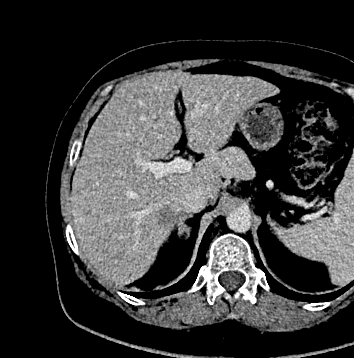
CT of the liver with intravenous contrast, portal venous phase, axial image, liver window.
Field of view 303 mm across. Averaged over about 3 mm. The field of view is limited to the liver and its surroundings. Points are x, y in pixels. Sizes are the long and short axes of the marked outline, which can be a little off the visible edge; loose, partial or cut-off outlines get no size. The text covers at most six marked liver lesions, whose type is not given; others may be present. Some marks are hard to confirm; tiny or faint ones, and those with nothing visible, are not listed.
FINDINGS: This slice shows two marked liver lesions. (1) 2.0 x 1.9 cm rounded hypoattenuating lesion in the right lobe, at (167, 217). (2) Hypoattenuating lesion in the right hepatic lobe, at (87, 212). This slice passes near its lower end. Lesion 1 is hypoattenuating to the liver parenchyma by about 25 HU (55 versus 80 HU).
IMPRESSION: Multiple liver lesions in the right lobe, up to 2.0 cm here.